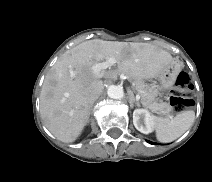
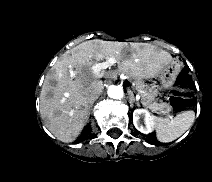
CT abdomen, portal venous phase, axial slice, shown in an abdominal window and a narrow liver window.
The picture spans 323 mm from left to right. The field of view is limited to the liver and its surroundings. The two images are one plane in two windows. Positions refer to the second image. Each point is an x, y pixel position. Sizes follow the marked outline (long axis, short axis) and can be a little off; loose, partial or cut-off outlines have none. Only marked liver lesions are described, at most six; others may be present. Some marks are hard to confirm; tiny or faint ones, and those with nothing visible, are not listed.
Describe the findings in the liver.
There are at least four marked areas on this slice; they are parts of at least three liver lesions. (1a) Lobulated mildly hypoattenuating part in the liver, at (83, 72). (1b) Hypoattenuating part, 28 by 23 mm, in the left hepatic lobe, at (127, 52). (2) Lobulated hypoattenuating lesion, 35 by 16 mm overall, in the right liver lobe, at (52, 82). (3) Rounded mildly hypoattenuating focal lesion, 15 by 14 mm, in the right liver lobe, at (57, 112).
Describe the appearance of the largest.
Part 1a's attenuation is about 95 HU; the adjacent liver is about 110 HU. It may consist of adjoining lesions.